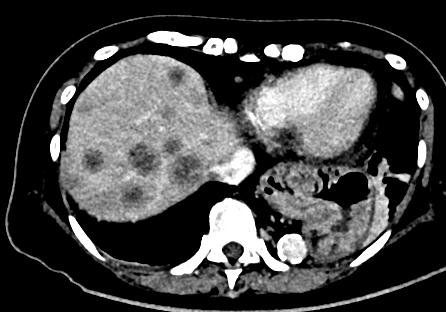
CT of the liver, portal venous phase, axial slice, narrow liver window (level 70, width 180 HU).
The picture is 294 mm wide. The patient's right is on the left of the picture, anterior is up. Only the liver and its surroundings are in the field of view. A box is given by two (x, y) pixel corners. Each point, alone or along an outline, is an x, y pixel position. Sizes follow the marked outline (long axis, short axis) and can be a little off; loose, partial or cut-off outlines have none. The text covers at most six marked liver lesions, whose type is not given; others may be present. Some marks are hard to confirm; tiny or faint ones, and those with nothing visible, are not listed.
- Findings: This slice shows eight marked liver lesions. (1) 36 x 26 mm hypoattenuating, poorly enhancing mass lesion in the liver, within (164, 138)-(205, 188). (2) Hypoattenuating mass lesion, in the right hepatic lobe, at (131, 196). This slice passes near its upper end. (3) 23 x 20 mm hypoattenuating, poorly enhancing lesion in the right hepatic lobe, within (128, 144)-(160, 176). (4) Round poorly enhancing, hypoattenuating lesion, 16 x 15 mm, in the right liver lobe, within (82, 149)-(104, 172). (5) Hypoattenuating lesion, 12 x 12 mm, in the liver, within (168, 67)-(185, 84). (6) Hypoattenuating, poorly enhancing focal lesion, 11 x 10 mm, in the right lobe, within (66, 175)-(81, 190).
- Appearance: Lesion 1 is hypoattenuating to the liver parenchyma by about 50 HU (50 versus 100 HU).
- Impression: Eight liver lesions on this slice. All are hypoattenuating to the liver.